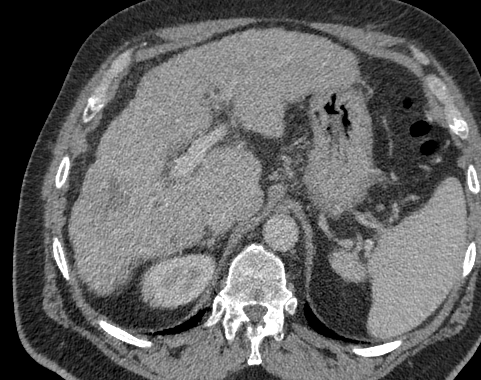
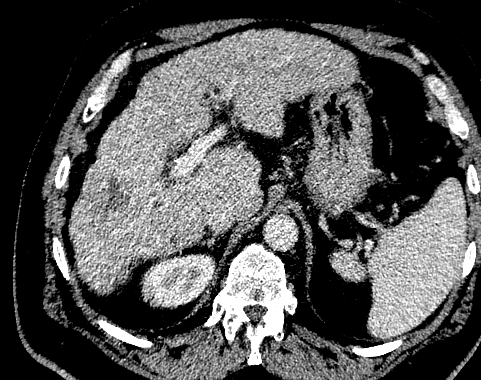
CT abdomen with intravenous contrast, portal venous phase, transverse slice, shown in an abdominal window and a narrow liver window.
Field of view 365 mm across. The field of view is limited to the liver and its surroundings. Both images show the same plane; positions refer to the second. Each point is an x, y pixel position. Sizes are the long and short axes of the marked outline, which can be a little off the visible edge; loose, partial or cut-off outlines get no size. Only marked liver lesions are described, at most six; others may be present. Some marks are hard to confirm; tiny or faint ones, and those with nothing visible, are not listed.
Description: A hypoattenuating mass is seen in the right hepatic lobe. It measures about 50 HU against about 75 HU in the liver around it. Position: (110, 195).
Conclusion: Hypoattenuating mass in the right hepatic lobe.